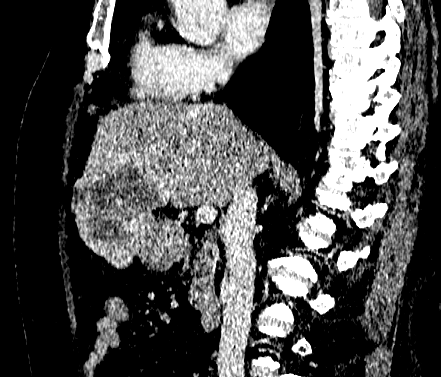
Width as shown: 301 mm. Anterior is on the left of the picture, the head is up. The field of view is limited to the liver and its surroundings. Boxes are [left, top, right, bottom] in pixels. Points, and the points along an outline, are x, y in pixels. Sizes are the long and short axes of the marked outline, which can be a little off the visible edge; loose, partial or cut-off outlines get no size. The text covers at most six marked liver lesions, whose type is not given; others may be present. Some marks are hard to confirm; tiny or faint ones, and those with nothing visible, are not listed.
CT abdomen, sagittal reformatted image, liver window, W 160 L 50.
- Findings: There is a hypoattenuating lesion in the left hepatic lobe, measuring about 60 by 46 mm.
- Appearance: Its attenuation is about 35 HU; the adjacent liver is about 70 HU. Its attenuation is heterogeneous, from about 5 to 75 HU.
- Position: [74, 164, 159, 246].
- Impression: Hypoattenuating lesion in the left hepatic lobe, 6.0 cm on this plane.